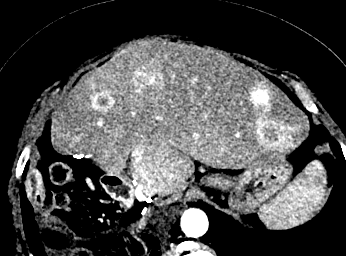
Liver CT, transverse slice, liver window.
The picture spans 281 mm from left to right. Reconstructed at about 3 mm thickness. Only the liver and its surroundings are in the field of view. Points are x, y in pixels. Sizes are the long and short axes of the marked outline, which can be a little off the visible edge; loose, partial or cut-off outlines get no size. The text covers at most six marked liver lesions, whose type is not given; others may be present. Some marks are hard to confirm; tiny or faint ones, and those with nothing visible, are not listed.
This slice shows four marked liver lesions. (1) Rounded faintly hyperattenuating lesion, 23 x 19 mm, in the liver, at (268, 134). (2) Hyperattenuating focal lesion, 17 x 16 mm, in the liver, at (101, 102). (3) Hyperattenuating lesion in the liver, at (140, 78). (4) 12 x 11 mm round hyperattenuating lesion in the liver, at (260, 96). Lesion 1's attenuation is about 90 HU; the adjacent liver is about 75 HU.